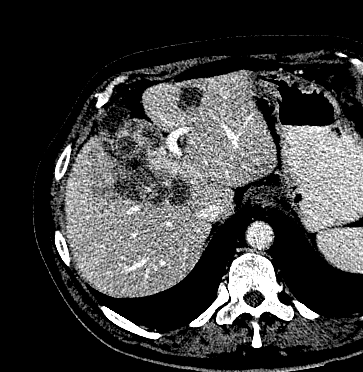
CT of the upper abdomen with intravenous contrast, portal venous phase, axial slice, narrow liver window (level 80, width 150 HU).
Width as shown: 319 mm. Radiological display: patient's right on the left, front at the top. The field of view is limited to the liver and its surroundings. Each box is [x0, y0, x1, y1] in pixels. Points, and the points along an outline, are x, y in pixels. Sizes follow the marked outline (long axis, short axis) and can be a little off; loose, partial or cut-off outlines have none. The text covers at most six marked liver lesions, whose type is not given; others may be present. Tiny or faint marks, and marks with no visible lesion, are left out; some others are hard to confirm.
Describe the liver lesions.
Two focal liver lesions are marked on this slice. (1) Large hypoattenuating, poorly enhancing mass, mainly in the right lobe, at (133, 179). (2) 25 by 22 mm rounded hypoattenuating lesion mainly in the left lobe, within [177, 85, 202, 109].
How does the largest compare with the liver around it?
Lesion 1 is hypoattenuating to the liver parenchyma by about 40 HU (50 versus 90 HU). It could be a cluster of lesions or two adjacent lesions that have merged.